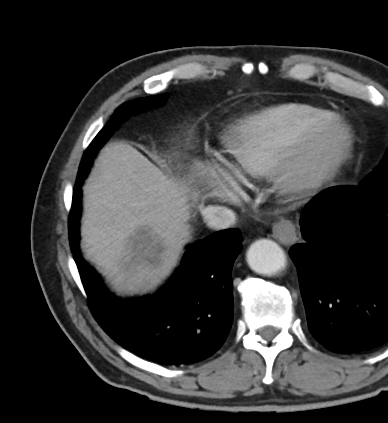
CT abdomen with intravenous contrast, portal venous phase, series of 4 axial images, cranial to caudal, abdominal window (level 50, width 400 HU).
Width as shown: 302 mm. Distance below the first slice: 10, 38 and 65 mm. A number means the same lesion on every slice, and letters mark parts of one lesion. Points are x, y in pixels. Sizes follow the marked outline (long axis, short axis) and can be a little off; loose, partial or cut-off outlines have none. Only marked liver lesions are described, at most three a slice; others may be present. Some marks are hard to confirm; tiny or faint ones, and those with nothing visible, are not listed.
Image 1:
(1) There is a hypoattenuating, poorly enhancing lesion in the right liver lobe. Its attenuation is about 40 HU; the adjacent liver is about 80 HU. Location on the image: (145, 246).
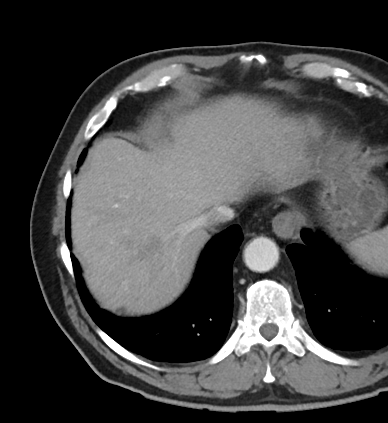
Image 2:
(1) A hypoattenuating focal lesion is seen in the right hepatic lobe; it measures about 26 x 14 mm on this slice. It measures about 65 HU against about 85 HU in the liver around it.
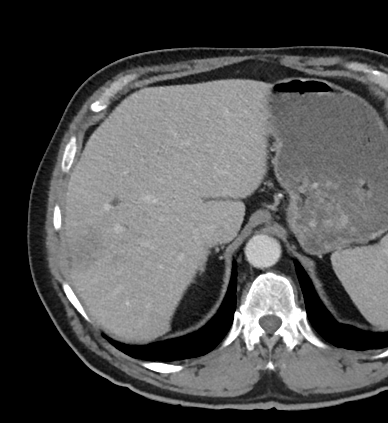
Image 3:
This slice shows two marked liver lesions. (2) Oval hypoattenuating mass, 39 x 29 mm, in the right lobe, at (82, 251). (3) Hypoattenuating lesion, 7 mm, in the right lobe, at (115, 201). Lesion 3 is too small to characterize. Lesion 2's attenuation is about 65 HU; the adjacent liver is about 90 HU.
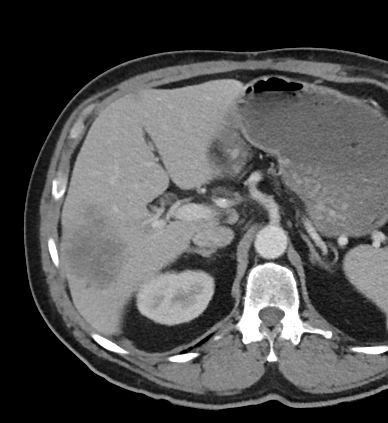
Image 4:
(2) Oval hypoattenuating, poorly enhancing lesion in the right liver lobe, about 67 x 51 mm. It is hypoattenuating to the liver parenchyma by about 40 HU (55 versus 95 HU).
Conclusion: Three marked liver lesions are seen on these slices in the right lobe. The largest has a longest axial diameter of 67 mm over all slices, spans 65 mm from top to bottom and holds about 86 mL.